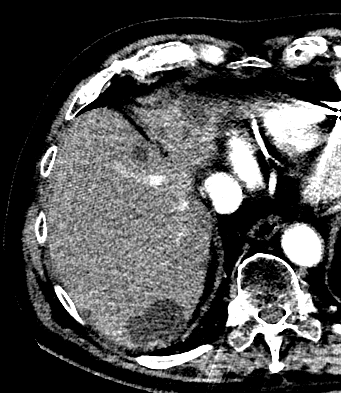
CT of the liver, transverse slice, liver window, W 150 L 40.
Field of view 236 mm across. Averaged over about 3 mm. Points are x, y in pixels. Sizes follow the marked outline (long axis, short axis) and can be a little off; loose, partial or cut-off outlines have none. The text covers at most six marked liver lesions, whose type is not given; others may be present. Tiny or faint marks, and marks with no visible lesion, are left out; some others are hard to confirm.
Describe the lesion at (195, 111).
Hypoattenuating focal lesion in the liver, abutting the liver capsule. This slice passes near its upper end. It is hypoattenuating to the liver parenchyma by about 30 HU (15 versus 45 HU).
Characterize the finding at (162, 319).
Hypoattenuating focal lesion in the right hepatic lobe, toward the back, about 41 by 28 mm. It is hypoattenuating to the liver parenchyma by about 35 HU (10 versus 45 HU).
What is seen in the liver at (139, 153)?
Hypoattenuating lesion in the right hepatic lobe, about 12 by 12 mm. It is hypoattenuating to the liver parenchyma by about 40 HU (5 versus 45 HU).